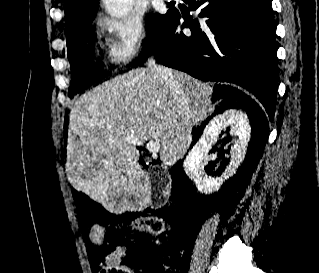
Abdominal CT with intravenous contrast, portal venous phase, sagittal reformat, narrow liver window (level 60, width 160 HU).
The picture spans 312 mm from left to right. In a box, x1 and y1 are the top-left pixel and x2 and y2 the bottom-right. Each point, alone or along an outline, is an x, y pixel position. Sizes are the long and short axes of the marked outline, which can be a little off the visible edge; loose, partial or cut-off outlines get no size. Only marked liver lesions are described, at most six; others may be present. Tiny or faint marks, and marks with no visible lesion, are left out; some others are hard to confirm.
Findings: Three focal liver lesions are marked on this plane. (1) Faintly hypoattenuating mass, in the liver, abutting the liver capsule, at (120, 198). (2) Mildly hypoattenuating lesion, in the liver, at (92, 160). (3) Hypoattenuating focal lesion, 10 by 7 mm, in the left hepatic lobe, outline 71,134 77,135 79,137 79,141 76,142 72,140. Lesion 1's attenuation is about 65 HU; the adjacent liver is about 80 HU.
IMPRESSION: Three liver lesions on this plane. All are hypoattenuating to the liver.